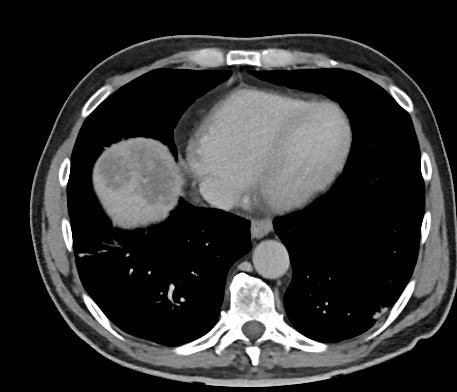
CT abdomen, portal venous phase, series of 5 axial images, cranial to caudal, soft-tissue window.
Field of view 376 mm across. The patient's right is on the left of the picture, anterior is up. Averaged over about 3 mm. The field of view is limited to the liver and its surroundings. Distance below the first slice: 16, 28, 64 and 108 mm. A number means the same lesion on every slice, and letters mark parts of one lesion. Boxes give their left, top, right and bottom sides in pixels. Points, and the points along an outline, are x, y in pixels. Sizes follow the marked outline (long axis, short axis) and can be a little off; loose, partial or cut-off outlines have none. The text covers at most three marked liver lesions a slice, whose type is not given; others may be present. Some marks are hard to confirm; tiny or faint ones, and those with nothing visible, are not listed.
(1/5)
(1) Large poorly enhancing, hypoattenuating mass lesion mainly in the right lobe, subcapsular. It is larger on the slices below. Its attenuation is about 60 HU; the adjacent liver is about 100 HU. Location on the image: (134, 166).
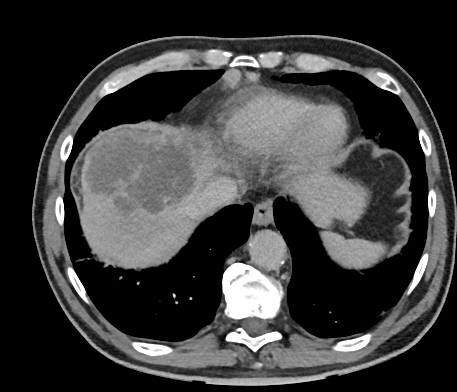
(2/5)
(1) Hypoattenuating, poorly enhancing lesion mainly in the right lobe, about 102 by 70 mm. It is hypoattenuating to the liver parenchyma by about 45 HU (40 versus 85 HU). Location on the image: left=86, top=131, right=205, bottom=214.
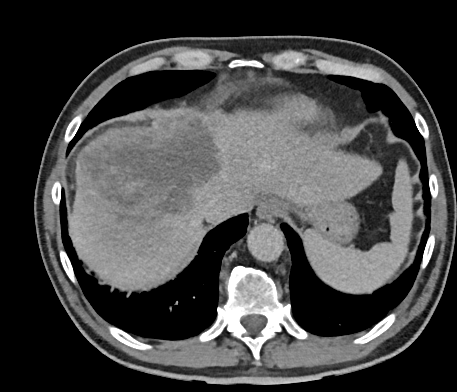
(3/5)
(1) This slice shows a poorly enhancing, hypoattenuating mass mostly in the right hepatic lobe, about 120 by 80 mm. It is hypoattenuating to the liver parenchyma by about 40 HU (40 versus 80 HU). Position: left=82, top=116, right=220, bottom=224.
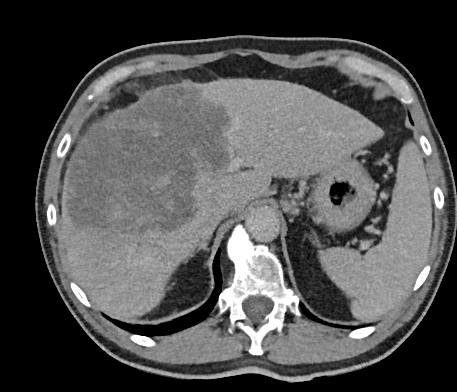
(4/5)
(1) There is a hypoattenuating, poorly enhancing lesion mostly in the right hepatic lobe, measuring about 156 by 108 mm. Its attenuation is about 35 HU; the adjacent liver is about 80 HU. Position: left=66, top=85, right=229, bottom=235.
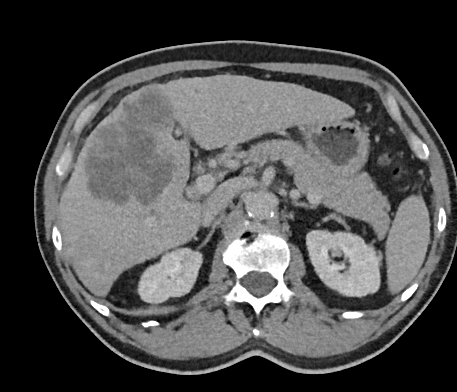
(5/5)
(1) Poorly enhancing, hypoattenuating lesion mainly in the right lobe, about 104 by 74 mm. Its attenuation is about 40 HU; the adjacent liver is about 85 HU. Position: left=84, top=87, right=175, bottom=204.
Conclusion: The scan holds one marked liver lesion in the right lobe. It is 13.8 x 13.2 x 14.0 cm in extent (transverse x anteroposterior x craniocaudal), about 960 mL.